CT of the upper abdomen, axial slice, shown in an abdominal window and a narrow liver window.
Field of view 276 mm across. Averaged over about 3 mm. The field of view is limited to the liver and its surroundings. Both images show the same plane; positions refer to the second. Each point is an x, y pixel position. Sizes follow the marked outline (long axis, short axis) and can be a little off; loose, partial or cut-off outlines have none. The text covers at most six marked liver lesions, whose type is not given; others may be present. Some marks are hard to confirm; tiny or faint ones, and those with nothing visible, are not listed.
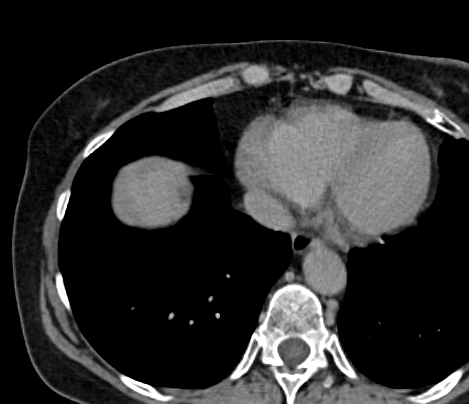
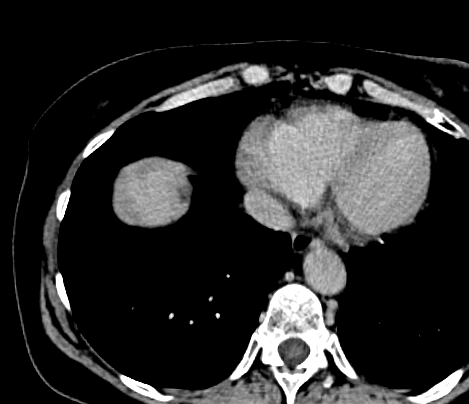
Findings: This slice shows a round hypoattenuating lesion in the right lobe, subcapsular, about 11 x 9 mm. It is hypoattenuating to the liver parenchyma by about 45 HU (25 versus 70 HU). Location on the image: (182, 194).
IMPRESSION: Round hypoattenuating lesion in the right lobe, 1.1 cm on this slice.